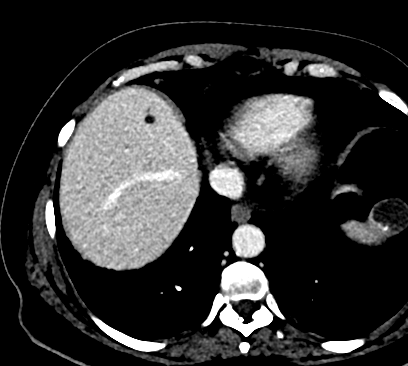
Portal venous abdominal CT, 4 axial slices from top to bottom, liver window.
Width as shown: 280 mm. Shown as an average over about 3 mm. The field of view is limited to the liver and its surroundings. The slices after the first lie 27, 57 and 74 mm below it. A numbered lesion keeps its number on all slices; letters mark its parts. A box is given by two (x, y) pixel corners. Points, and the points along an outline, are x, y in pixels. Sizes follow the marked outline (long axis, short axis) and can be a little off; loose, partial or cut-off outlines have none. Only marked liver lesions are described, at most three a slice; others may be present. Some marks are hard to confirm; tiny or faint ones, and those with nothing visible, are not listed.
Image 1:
(1) There is a hypoattenuating lesion in the liver, measuring about 7 mm. At this size it is too small to characterize. Its bounding box is (145, 115)-(154, 123).
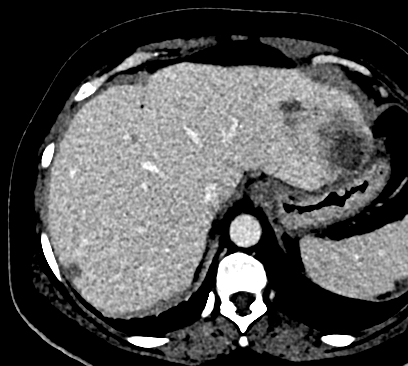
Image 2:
There are four marked areas on this slice; they are parts of two liver lesions. (2a) Round hypoattenuating, poorly enhancing part in the left hepatic lobe, at (345, 147). This slice passes near its upper end. (3) 11 x 11 mm rounded hypoattenuating lesion in the right hepatic lobe, posteriorly, within (66, 263)-(81, 277). (2b) Poorly enhancing, hypoattenuating part in the left lobe, at (288, 108). It is larger on the slices below. Part 2a's attenuation is about 50 HU; the adjacent liver is about 100 HU.
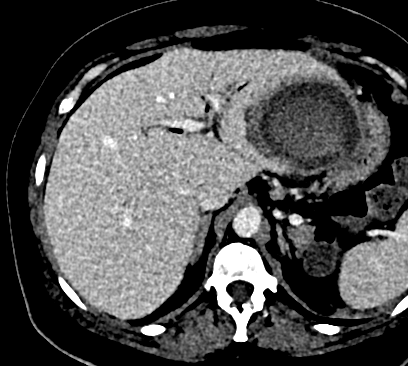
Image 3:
(2) There is a hypoattenuating, poorly enhancing lesion mostly in the left hepatic lobe, measuring about 81 x 64 mm. Its attenuation is about 55 HU; the adjacent liver is about 110 HU. Location on the image: (245, 76)-(359, 167).
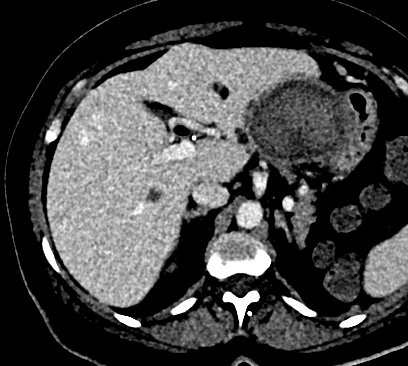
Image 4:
Two marked liver lesions are seen on this slice. (2) Large poorly enhancing, hypoattenuating mass lesion mostly in the left hepatic lobe, at (298, 119). (4) 10 x 10 mm rounded poorly enhancing, hypoattenuating lesion in the right liver lobe, within (149, 188)-(162, 201). Lesion 2 measures about 55 HU against about 110 HU in the liver around it.
IMPRESSION: Four marked liver lesions are seen on these slices in both lobes.